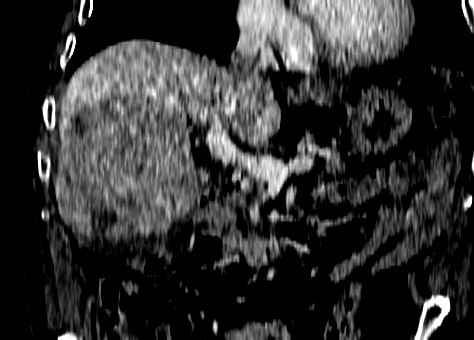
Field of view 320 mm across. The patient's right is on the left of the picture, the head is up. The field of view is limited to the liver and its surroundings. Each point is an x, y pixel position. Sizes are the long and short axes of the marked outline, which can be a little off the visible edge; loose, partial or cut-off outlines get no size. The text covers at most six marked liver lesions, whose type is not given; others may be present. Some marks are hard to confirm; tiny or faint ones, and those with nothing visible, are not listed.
CT of the liver, portal venous phase, coronal reconstruction, liver window.
- Findings: A large hypoattenuating lesion is seen in the right liver lobe.
- Appearance: It is hypoattenuating to the liver parenchyma by about 25 HU (90 versus 115 HU). It shows heterogeneous contrast enhancement, from about 40 to 115 HU.
- Position: (128, 186).
- Impression: Large hypoattenuating lesion in the right liver lobe on this plane.